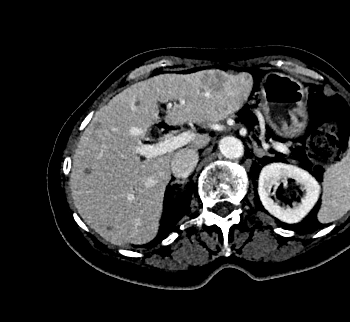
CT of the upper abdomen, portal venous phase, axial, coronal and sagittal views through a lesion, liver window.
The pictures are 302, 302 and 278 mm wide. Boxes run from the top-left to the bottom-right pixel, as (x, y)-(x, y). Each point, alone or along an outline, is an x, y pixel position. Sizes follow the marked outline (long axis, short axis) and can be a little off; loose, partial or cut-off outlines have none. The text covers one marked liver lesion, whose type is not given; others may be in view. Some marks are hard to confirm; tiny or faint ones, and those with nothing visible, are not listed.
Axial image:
This slice shows a hypoattenuating focal lesion in the left lobe, about 22 x 17 mm. It measures about 105 HU against about 125 HU in the liver around it. Its outline runs through (213, 72) (219, 72) (225, 78) (223, 87) (218, 91) (213, 91) (207, 88) (201, 81) (201, 77) (204, 73).
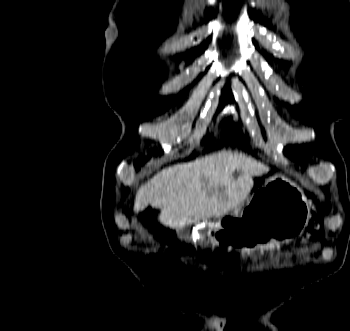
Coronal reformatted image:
30 x 17 mm. Outline: (202, 176) (210, 176) (211, 178) (213, 178) (214, 181) (217, 181) (218, 183) (222, 183) (223, 185) (225, 185) (227, 201) (223, 201) (221, 203) (220, 201) (215, 201) (214, 198) (210, 198) (209, 196) (207, 196) (205, 190) (202, 189) (201, 187).
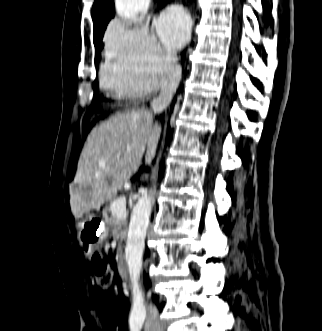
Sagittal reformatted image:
21 x 17 mm. Outline: (78, 181) (83, 181) (84, 183) (89, 183) (91, 185) (92, 198) (87, 203) (80, 201) (80, 199) (76, 198) (73, 194) (72, 185) (73, 183) (77, 183).
Summary: The lesion spans 25 mm transverse, 18 mm anteroposterior and 24 mm craniocaudal, volume about 4.4 mL.